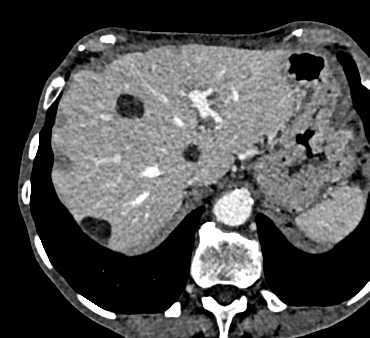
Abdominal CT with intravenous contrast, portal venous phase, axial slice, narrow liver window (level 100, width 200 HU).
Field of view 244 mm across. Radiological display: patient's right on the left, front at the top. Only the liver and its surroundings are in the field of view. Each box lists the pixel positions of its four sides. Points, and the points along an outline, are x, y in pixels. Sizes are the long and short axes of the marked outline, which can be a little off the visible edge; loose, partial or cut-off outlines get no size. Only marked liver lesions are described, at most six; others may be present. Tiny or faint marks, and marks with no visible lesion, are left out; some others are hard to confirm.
FINDINGS: Three marked liver lesions are seen on this slice. (1) 2.2 x 1.5 cm hypoattenuating lesion in the right liver lobe, posteriorly, within left=81, top=217, right=110, bottom=243. (2) Hypoattenuating lesion, 1.9 x 1.5 cm, in the liver, within left=117, top=95, right=143, bottom=117. (3) Rounded hypoattenuating focal lesion, 1.2 x 1.1 cm, in the liver, within left=184, top=145, right=199, bottom=161. Lesion 1 is hypoattenuating to the liver parenchyma by about 95 HU (25 versus 120 HU). It is well circumscribed.
Impression: Multiple liver lesions, up to 2.2 cm here. All are hypoattenuating to the liver.